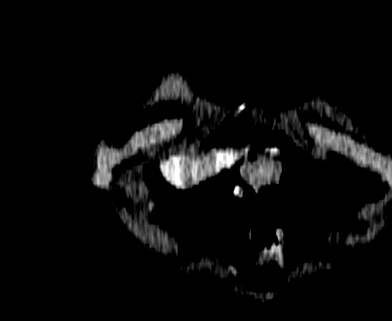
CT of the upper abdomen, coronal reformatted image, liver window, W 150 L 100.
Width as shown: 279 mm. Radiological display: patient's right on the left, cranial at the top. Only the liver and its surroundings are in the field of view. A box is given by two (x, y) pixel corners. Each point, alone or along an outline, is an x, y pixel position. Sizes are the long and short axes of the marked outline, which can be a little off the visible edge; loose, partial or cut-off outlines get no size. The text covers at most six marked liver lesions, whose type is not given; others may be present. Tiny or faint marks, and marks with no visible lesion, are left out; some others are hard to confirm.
A mass lesion is seen in the left hepatic lobe, subcapsular. Its attenuation is heterogeneous. Location on the image: (188, 172).